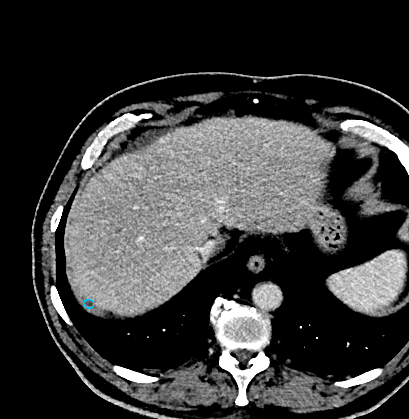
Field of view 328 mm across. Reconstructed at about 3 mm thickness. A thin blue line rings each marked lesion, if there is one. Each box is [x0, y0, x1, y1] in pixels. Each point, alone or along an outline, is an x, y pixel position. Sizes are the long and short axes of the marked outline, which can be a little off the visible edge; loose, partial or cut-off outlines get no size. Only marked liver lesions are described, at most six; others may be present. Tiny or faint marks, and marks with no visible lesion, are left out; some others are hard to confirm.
CT abdomen with intravenous contrast, portal venous phase, axial slice, liver window.
{"findings": "There is a hypoattenuating lesion in the right lobe, toward the back, measuring about 7 mm. At this size it is too small to characterize.", "impression": "Hypoattenuating lesion in the right lobe, up to 7 mm here."}